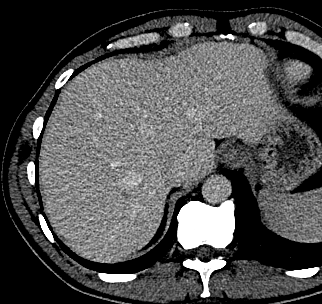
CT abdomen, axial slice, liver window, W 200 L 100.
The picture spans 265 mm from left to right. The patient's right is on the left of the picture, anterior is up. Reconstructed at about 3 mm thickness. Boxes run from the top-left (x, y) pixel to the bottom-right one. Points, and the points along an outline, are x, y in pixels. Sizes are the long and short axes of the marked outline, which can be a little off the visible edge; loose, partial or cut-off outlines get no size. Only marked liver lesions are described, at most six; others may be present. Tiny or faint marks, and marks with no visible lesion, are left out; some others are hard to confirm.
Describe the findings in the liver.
There is a hypoattenuating lesion in the right hepatic lobe. It is larger on the slices above.
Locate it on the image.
Position: (124, 194).